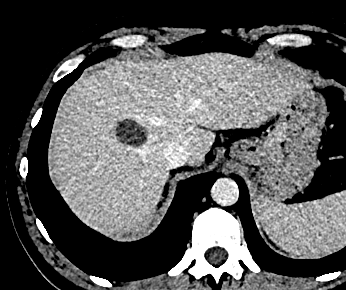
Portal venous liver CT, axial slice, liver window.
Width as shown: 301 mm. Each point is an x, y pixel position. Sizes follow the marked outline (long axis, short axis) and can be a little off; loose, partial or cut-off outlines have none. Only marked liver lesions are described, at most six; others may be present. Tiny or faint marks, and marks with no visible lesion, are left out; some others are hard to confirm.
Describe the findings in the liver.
Hypoattenuating lesion mainly in the right lobe, about 2.8 x 2.2 cm.
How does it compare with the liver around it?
It measures about 30 HU against about 105 HU in the liver around it. It is well circumscribed.